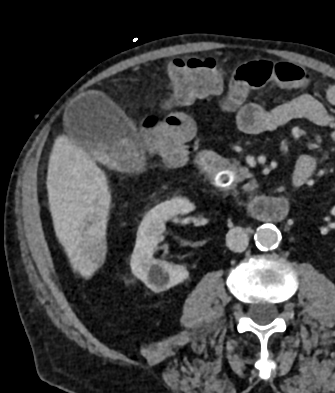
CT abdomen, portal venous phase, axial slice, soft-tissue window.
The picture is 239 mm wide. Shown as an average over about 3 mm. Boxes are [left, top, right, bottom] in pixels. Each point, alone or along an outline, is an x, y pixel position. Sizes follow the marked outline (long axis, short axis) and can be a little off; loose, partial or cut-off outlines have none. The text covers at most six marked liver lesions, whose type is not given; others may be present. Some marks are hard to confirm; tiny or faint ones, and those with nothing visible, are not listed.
Hypoattenuating lesion in the right lobe, subcapsular. It is larger on the slices above. It is hypoattenuating to the liver parenchyma by about 25 HU (75 versus 100 HU). Location on the image: (91, 252).